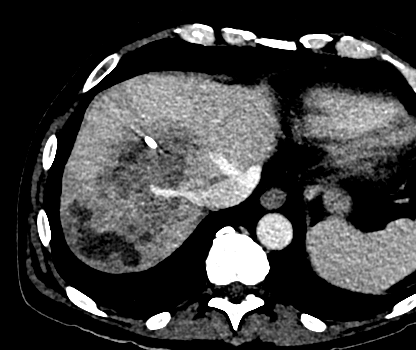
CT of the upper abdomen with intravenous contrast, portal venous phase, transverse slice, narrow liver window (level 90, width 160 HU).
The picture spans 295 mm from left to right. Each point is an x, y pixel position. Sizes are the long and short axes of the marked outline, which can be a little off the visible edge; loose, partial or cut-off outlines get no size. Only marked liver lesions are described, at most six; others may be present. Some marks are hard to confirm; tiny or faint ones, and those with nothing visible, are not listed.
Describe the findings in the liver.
A lobulated hypoattenuating mass is seen mostly in the right hepatic lobe; it measures about 119 by 66 mm overall on this slice.
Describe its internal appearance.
It measures about 65 HU against about 100 HU in the liver around it. It is heterogeneous, ranging from about 25 to 95 HU. It could be a cluster of lesions or two adjacent lesions that have merged. It contains markedly hyperattenuating material (over 1000 HU).